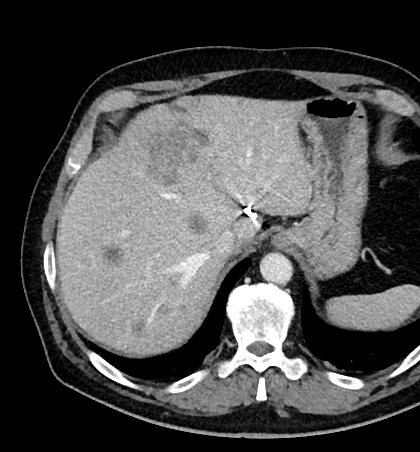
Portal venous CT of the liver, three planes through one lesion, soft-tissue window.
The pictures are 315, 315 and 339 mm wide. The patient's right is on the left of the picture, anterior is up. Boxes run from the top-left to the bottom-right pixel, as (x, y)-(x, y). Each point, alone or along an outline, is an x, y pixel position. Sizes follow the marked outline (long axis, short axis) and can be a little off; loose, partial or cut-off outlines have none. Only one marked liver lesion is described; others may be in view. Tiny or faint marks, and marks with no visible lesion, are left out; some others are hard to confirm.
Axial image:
This slice shows a round hypoattenuating, poorly enhancing focal lesion in the right liver lobe, about 19 by 17 mm. It is hypoattenuating to the liver parenchyma by about 55 HU (55 versus 110 HU). Its outline runs through (109, 245) (115, 245) (119, 247) (123, 252) (122, 261) (117, 266) (108, 265) (103, 261) (102, 248).
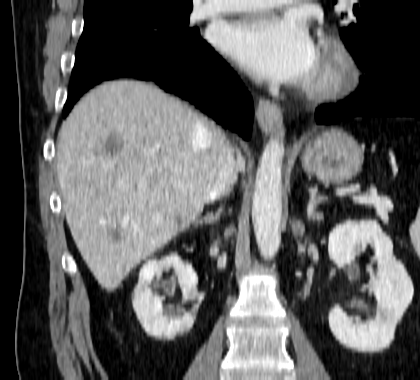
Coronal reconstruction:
22 by 17 mm. Outline: (109, 132) (118, 132) (118, 135) (121, 136) (121, 139) (123, 140) (123, 147) (120, 155) (114, 155) (113, 159) (108, 159) (108, 156) (103, 155) (102, 151) (102, 140) (105, 139) (105, 136) (109, 135).
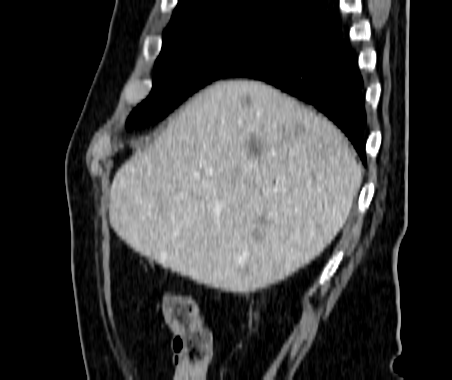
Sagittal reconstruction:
21 by 16 mm. Its outline runs through (251, 132) (257, 132) (257, 135) (261, 136) (261, 139) (264, 140) (264, 143) (266, 144) (267, 151) (265, 152) (265, 155) (260, 155) (259, 159) (253, 159) (252, 155) (247, 155) (245, 140) (247, 139) (247, 136) (251, 135).
Conclusion: The lesion is 1.6 x 1.7 x 2.1 cm in extent (transverse x anteroposterior x craniocaudal), about 2.9 mL.